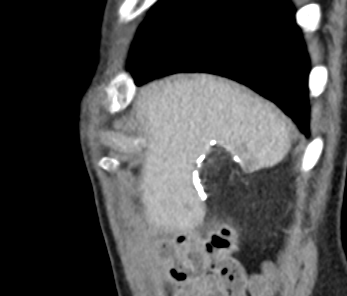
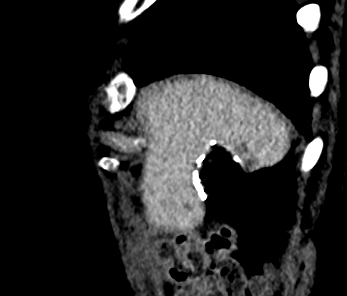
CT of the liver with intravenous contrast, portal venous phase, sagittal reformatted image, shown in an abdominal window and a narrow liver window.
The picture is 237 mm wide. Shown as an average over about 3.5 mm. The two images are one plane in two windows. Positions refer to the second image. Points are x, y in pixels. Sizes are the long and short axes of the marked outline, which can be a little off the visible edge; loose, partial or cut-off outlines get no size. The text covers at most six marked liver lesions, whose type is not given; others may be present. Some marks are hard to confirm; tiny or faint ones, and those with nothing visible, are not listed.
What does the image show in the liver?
This plane shows three marked areas, which belong to two liver lesions. (1a) 11 by 10 mm rounded hypoattenuating part in the right liver lobe, posteriorly, at (240, 149). (1b) 10 by 9 mm rounded hypoattenuating part in the right liver lobe, toward the back, subcapsular, at (249, 162). (2) 6 by 4 mm hypoattenuating lesion in the right liver lobe, at (187, 206). Lesion 2 is too small to characterize.
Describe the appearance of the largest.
Part 1a is hypoattenuating to the liver parenchyma by about 35 HU (85 versus 120 HU).